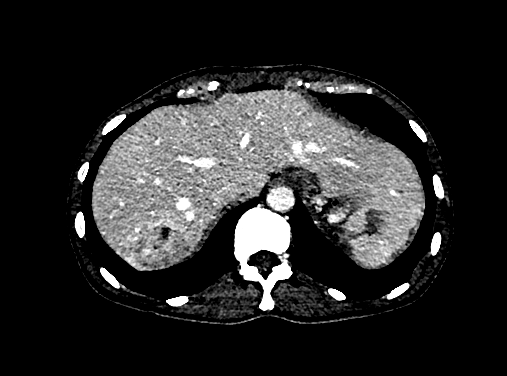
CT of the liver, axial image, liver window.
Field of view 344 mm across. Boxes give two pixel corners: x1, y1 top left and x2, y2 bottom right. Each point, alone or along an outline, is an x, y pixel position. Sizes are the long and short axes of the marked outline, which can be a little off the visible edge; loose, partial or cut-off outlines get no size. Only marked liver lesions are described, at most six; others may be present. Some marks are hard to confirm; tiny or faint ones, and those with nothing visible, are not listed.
Description: A heterogeneous lesion is seen in the right lobe, toward the back. It is heterogeneous, ranging from about 75 to 160 HU. It lies at (155, 244).
Impression: Heterogeneous lesion in the right lobe.